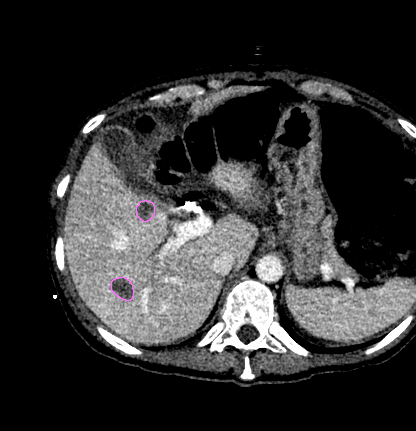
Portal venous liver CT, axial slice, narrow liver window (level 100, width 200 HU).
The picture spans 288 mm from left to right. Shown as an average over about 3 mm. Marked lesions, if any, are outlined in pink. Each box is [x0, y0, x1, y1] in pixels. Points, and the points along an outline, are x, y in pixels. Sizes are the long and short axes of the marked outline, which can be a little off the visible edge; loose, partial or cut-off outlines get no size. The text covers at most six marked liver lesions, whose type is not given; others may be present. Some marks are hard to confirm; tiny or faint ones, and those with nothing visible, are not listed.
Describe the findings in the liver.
This slice shows two marked liver lesions. (1) Ovoid poorly enhancing, hypoattenuating lesion, 17 x 12 mm, in the right lobe, posteriorly, at (122, 287). (2) Hypoattenuating focal lesion, 13 x 12 mm, in the right liver lobe, at (145, 210).
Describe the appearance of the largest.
Lesion 1 is hypoattenuating to the liver parenchyma by about 65 HU (60 versus 125 HU).